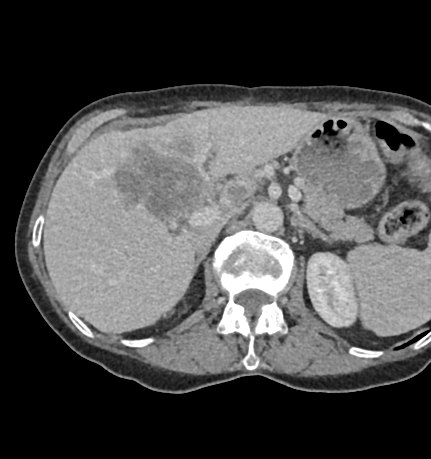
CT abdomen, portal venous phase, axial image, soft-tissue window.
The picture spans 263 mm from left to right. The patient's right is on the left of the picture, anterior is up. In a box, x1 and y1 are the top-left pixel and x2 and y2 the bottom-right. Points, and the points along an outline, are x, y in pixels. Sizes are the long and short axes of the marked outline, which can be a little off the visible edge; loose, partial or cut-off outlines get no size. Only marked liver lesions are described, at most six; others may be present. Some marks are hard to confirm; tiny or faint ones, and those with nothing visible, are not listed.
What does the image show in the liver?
This slice shows a poorly enhancing, hypoattenuating mass lesion in the liver, about 57 x 51 mm.
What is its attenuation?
It is hypoattenuating to the liver parenchyma by about 50 HU (50 versus 100 HU).
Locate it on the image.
Its bounding box is x1=114 y1=139 x2=204 y2=219.